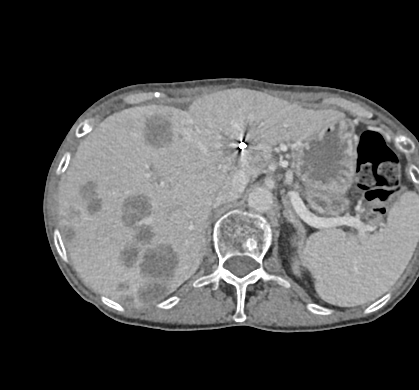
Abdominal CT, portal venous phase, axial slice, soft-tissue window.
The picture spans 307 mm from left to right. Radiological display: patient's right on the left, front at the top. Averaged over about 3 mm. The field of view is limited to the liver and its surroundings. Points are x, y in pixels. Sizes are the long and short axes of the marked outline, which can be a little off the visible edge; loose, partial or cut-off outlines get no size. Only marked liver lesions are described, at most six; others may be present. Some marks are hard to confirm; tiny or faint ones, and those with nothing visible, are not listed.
There are at least seven marked areas on this slice; they are parts of at least three liver lesions. (1a) Hypoattenuating part in the right hepatic lobe, 81 x 40 mm overall, at (158, 263). (2) Round poorly enhancing, hypoattenuating focal lesion, 26 x 24 mm, in the liver, at (157, 129). (1b) 24 x 14 mm oval hypoattenuating, poorly enhancing part in the right liver lobe, at (92, 202). (1c) Hypoattenuating, poorly enhancing part in the right lobe, at (69, 230). (1d) Hypoattenuating, poorly enhancing part in the right liver lobe, posteriorly, at (127, 301). (3) Hypoattenuating lesion, in the liver, at (258, 161). It is larger on the slices above. Part 1a is hypoattenuating to the liver parenchyma by about 55 HU (45 versus 100 HU). It is partially enhancing, ranging from about 25 to 85 HU. It may consist of adjoining lesions. It is well circumscribed.